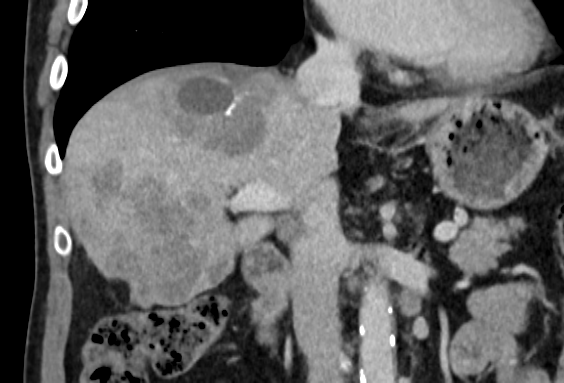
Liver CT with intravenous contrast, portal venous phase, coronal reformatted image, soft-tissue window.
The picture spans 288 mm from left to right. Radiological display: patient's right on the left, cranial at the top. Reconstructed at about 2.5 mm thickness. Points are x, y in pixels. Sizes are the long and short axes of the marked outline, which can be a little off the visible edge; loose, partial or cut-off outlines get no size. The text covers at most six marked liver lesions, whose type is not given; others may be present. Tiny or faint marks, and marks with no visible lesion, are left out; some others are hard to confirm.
This plane shows two marked liver lesions. (1) Large lobulated hypoattenuating mass in the right liver lobe, subcapsular, at (161, 248). (2) Large hypoattenuating lesion, mainly in the right lobe, abutting the liver capsule, at (223, 106). Lesion 1 measures about 70 HU against about 100 HU in the liver around it. It enhances unevenly, from about 50 to 100 HU. It could be a cluster of lesions or two adjacent lesions that have merged.